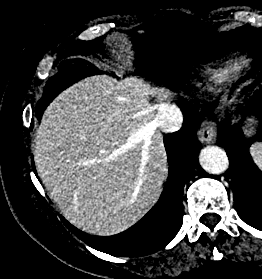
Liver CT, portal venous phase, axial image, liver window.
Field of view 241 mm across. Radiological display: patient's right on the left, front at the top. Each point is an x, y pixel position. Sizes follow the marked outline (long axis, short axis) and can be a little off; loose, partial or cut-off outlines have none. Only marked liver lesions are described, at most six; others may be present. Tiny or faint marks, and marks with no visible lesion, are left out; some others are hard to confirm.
- Findings: There is a hypoattenuating lesion in the liver, measuring about 9 mm. It is too small to characterize.
- Position: (152, 100).
- Impression: Hypoattenuating lesion in the liver, 9 mm on this slice.